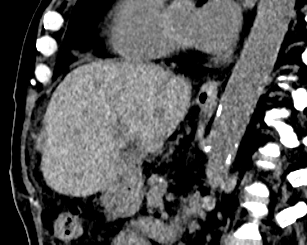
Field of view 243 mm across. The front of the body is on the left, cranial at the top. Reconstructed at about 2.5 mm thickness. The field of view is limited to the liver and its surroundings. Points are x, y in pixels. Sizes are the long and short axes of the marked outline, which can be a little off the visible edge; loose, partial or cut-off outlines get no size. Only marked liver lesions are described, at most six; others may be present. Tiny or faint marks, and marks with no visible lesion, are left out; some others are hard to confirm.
Liver CT, sagittal reformat, liver window.
This plane shows a focal lesion in the left hepatic lobe. Location on the image: (131, 152).